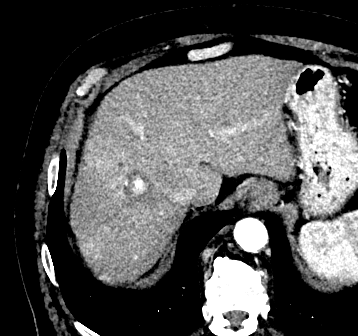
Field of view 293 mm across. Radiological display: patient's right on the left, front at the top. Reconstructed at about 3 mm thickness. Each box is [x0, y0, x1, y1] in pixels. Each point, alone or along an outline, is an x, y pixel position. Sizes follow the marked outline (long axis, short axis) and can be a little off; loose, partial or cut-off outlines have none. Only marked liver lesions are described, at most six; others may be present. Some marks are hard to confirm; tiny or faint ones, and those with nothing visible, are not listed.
CT of the upper abdomen, axial slice, liver window, W 180 L 40.
{"findings": "A round heterogeneous lesion is seen in the right liver lobe; it measures about 28 x 24 mm on this slice.", "position": "[122, 173, 151, 200].", "impression": "Round heterogeneous lesion in the right liver lobe, 2.8 cm on this slice."}